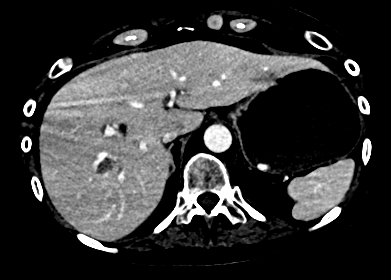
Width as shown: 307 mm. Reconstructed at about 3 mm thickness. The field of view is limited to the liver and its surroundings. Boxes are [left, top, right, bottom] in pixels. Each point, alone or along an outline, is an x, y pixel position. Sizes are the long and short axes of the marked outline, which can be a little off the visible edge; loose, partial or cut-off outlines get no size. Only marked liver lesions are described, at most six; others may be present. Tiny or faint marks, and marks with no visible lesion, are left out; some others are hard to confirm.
CT of the liver with intravenous contrast, portal venous phase, axial image, narrow liver window (level 110, width 150 HU).
This slice shows an ovoid hypoattenuating lesion in the right hepatic lobe, about 15 x 10 mm. It is hypoattenuating to the liver parenchyma by about 55 HU (65 versus 120 HU). Its bounding box is [97, 158, 113, 172].